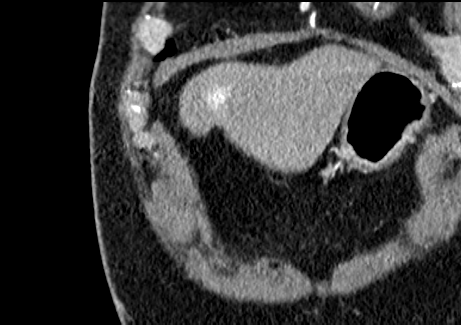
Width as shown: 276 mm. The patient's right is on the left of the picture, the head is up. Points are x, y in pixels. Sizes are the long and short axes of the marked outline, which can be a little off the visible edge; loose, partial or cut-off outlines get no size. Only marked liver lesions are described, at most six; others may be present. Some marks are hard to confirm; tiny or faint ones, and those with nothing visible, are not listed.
Abdominal CT, coronal reformatted image, abdominal window (level 50, width 400 HU).
- Findings: This plane shows a hyperattenuating lesion in the left liver lobe, about 20 x 13 mm.
- Appearance: Its attenuation is about 185 HU; the adjacent liver is about 95 HU.
- Impression: Hyperattenuating lesion in the left liver lobe, up to 2.0 cm here.